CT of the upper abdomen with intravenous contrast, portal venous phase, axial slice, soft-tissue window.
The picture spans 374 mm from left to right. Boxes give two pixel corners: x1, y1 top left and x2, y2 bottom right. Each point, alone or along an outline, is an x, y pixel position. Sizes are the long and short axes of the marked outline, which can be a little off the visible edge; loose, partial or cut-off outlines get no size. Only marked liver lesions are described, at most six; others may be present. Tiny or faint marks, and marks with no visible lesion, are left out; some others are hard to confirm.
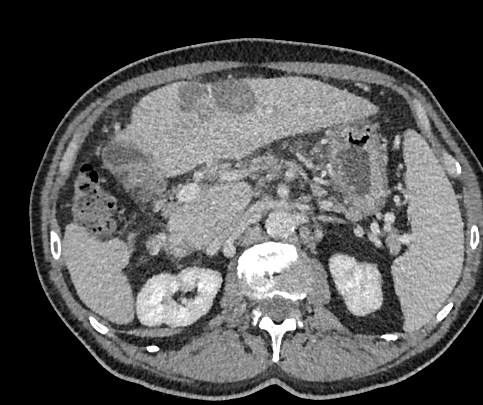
Findings: One marked liver lesion appears as at least two separate parts on this slice. (1a) Oval poorly enhancing, hypoattenuating part mostly in the left hepatic lobe, subcapsular, at (234, 95). This slice passes near its lower end. (1b) Poorly enhancing, hypoattenuating part in the liver, at (192, 96). It is larger on the slices above. Part 1a is hypoattenuating to the liver parenchyma by about 55 HU (45 versus 100 HU). It is well circumscribed.